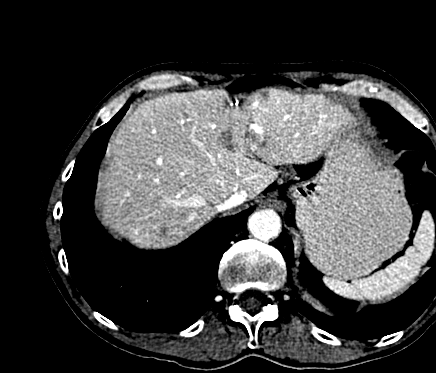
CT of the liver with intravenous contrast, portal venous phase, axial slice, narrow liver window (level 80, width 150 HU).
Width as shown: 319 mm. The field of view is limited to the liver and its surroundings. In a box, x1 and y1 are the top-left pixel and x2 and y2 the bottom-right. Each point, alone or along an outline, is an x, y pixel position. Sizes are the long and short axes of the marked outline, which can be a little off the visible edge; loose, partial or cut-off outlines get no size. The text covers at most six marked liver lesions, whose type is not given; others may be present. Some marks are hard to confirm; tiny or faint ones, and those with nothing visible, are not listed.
{"findings": "This slice shows four marked liver lesions. (1) Hypoattenuating lesion, 1.5 x 1.0 cm, in the left hepatic lobe, within x1=220 y1=132 x2=236 y2=150. (2) Hypoattenuating focal lesion, 0.8 cm, in the left lobe, within x1=260 y1=90 x2=268 y2=99. (3) Hypoattenuating focal lesion, 0.6 cm, in the right liver lobe, within x1=160 y1=226 x2=167 y2=233. (4) Hypoattenuating lesion, in the left lobe, at (262, 144). At this size, lesions 2 and 3 are too small to characterize.", "appearance": "Lesion 1's attenuation is about 75 HU; the adjacent liver is about 105 HU.", "impression": "Four liver lesions in both lobes, the largest 1.5 cm on this slice. All are hypoattenuating to the liver."}